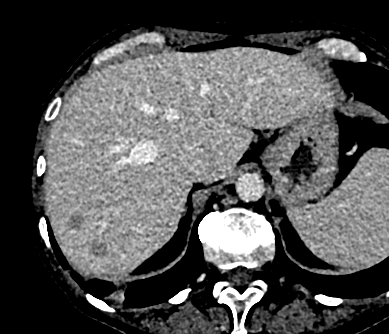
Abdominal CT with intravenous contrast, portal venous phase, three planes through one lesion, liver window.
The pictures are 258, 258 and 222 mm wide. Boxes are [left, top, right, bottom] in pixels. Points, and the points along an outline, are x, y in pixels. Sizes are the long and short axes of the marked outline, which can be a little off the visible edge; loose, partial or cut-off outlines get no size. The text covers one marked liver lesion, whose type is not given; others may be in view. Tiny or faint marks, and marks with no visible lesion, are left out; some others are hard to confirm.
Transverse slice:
There is a round hypoattenuating lesion in the right liver lobe, posteriorly, measuring about 1.2 x 1.1 cm. Its attenuation is about 70 HU; the adjacent liver is about 95 HU. Location on the image: [90, 240, 107, 256].
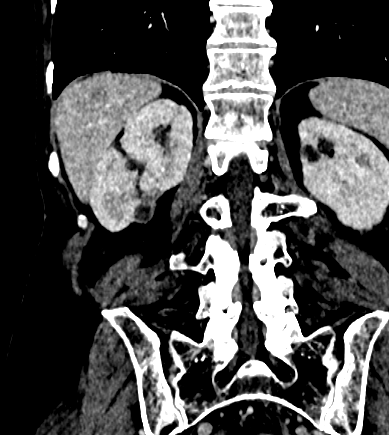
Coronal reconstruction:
1.2 x 1.2 cm. Position: [90, 86, 107, 101].
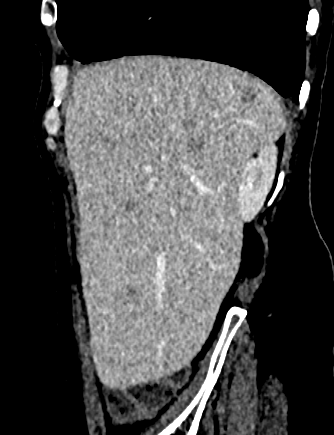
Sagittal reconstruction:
1.2 x 1.1 cm. Its bounding box is [241, 86, 256, 101].
Conclusion: The lesion spans 12 mm transverse, 11 mm anteroposterior and 11 mm craniocaudal, volume about 0.78 mL.